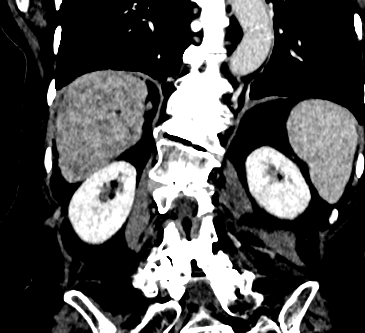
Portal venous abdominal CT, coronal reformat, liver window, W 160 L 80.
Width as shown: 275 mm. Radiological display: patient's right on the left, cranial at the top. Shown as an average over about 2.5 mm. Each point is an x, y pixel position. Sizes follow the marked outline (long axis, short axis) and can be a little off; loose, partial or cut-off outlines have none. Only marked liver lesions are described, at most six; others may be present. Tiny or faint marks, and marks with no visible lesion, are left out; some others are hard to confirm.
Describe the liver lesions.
A hypoattenuating lesion is seen in the right liver lobe; it measures about 12 by 8 mm on this plane.
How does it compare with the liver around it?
It is hypoattenuating to the liver parenchyma by about 20 HU (60 versus 80 HU).
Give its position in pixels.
It lies at (73, 167).